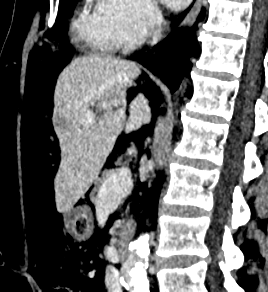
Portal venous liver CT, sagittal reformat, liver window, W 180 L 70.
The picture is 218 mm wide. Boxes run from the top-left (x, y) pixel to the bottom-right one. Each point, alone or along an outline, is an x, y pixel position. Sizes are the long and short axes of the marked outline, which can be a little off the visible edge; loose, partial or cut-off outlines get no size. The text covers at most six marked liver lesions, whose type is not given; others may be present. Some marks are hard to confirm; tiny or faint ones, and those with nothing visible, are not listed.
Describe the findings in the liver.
An ovoid hypoattenuating focal lesion is seen in the left hepatic lobe, subcapsular; it measures about 14 by 10 mm on this plane.
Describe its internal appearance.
Its attenuation is about 70 HU; the adjacent liver is about 100 HU.
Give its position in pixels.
Its outline runs through 56,114 59,114 60,116 65,118 66,121 65,128 59,128 55,125 54,117.